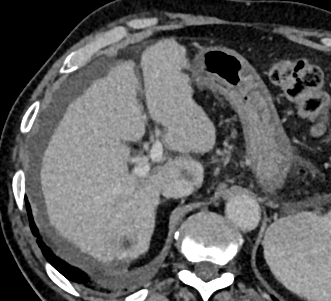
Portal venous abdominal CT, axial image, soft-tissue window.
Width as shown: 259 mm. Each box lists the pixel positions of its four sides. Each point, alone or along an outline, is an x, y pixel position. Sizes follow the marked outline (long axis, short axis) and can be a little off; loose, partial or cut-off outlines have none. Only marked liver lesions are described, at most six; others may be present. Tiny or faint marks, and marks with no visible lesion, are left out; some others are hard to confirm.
- Findings: A hypoattenuating, poorly enhancing lesion is seen in the right hepatic lobe, posteriorly.
- Appearance: Its attenuation is about 45 HU; the adjacent liver is about 95 HU.
- Position: It lies at (125, 242).
- Impression: Hypoattenuating, poorly enhancing lesion in the right hepatic lobe.